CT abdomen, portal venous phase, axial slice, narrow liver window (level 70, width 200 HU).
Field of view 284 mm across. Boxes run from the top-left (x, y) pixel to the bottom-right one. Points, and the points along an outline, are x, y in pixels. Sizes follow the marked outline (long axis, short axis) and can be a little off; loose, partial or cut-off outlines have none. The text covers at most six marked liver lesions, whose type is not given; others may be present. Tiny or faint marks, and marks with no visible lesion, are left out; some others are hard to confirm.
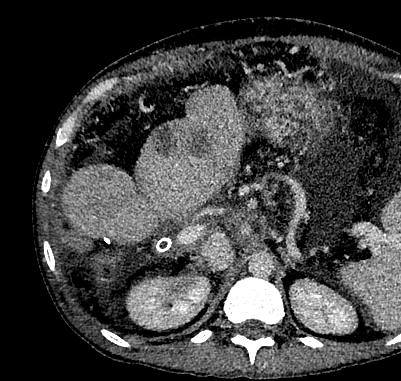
On this image: This slice shows a lobulated poorly enhancing, hypoattenuating lesion in the liver. Its attenuation is about 45 HU; the adjacent liver is about 80 HU. Its outline is notched, as when neighboring lesions touch. Position: (165, 141).
Impression: Lobulated poorly enhancing, hypoattenuating lesion in the liver on this slice.